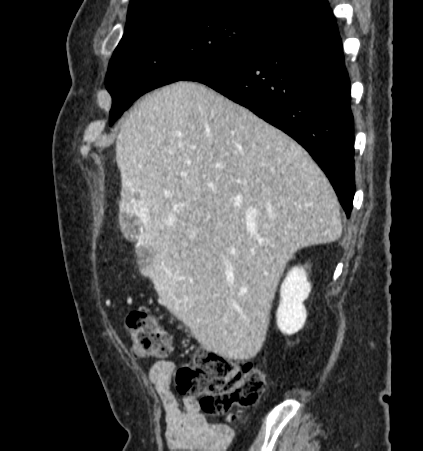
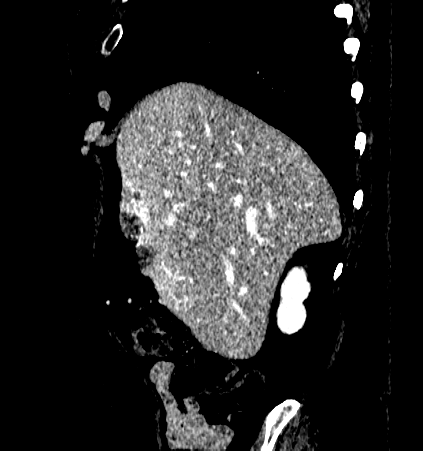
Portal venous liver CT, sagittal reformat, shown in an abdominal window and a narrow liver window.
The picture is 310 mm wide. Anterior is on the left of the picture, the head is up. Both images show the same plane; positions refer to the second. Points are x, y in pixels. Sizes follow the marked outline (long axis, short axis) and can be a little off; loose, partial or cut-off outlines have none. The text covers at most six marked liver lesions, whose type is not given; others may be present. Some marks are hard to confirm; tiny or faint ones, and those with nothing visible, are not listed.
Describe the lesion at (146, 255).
Hypoattenuating, poorly enhancing lesion in the right lobe, anteriorly, subcapsular, about 17 x 14 mm. Its attenuation is about 60 HU; the adjacent liver is about 120 HU.
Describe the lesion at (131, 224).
Hypoattenuating lesion in the right hepatic lobe, anteriorly, subcapsular, about 19 x 14 mm.